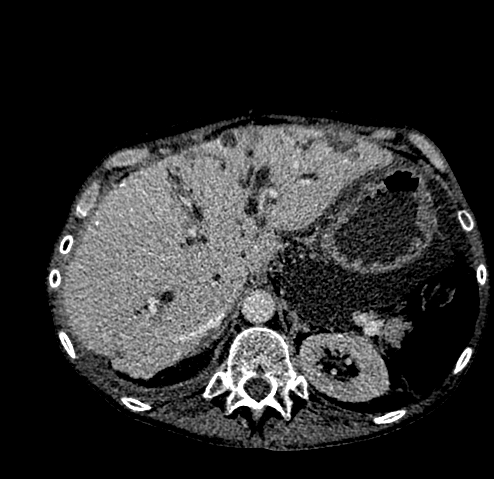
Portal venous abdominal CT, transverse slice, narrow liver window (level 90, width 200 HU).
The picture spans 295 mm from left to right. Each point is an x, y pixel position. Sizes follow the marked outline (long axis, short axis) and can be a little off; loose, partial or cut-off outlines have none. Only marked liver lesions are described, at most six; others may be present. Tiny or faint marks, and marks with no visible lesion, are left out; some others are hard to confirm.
- Findings: There are four marked areas on this slice; they are parts of three liver lesions. (1a) Hypoattenuating part, in the left liver lobe, at (249, 137). This slice passes near its upper end. (2) Poorly enhancing, hypoattenuating lesion in the left lobe, at (336, 142). (1b) Hypoattenuating part, in the liver, at (190, 156). It is larger on the slices below. (3) Hypoattenuating lesion, 5 mm, in the right lobe, at (118, 353). At this size, lesion 3 is too small to characterize.
- Appearance: Part 1a measures about 70 HU against about 105 HU in the liver around it.
- Impression: Multiple liver lesions in both lobes. All are hypoattenuating to the liver.